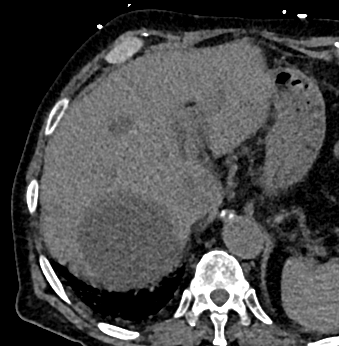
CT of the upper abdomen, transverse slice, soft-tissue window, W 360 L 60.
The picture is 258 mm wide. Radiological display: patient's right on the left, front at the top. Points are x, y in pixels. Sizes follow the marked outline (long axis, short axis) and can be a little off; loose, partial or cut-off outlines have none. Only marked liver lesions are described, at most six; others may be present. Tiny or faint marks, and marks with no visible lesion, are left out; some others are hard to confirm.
This slice shows at least two marked liver lesions. (1) 7.9 x 7.2 cm round lesion in the right hepatic lobe, subcapsular, at (125, 240). (2) 2.0 x 1.4 cm oval focal lesion in the liver, at (121, 125).